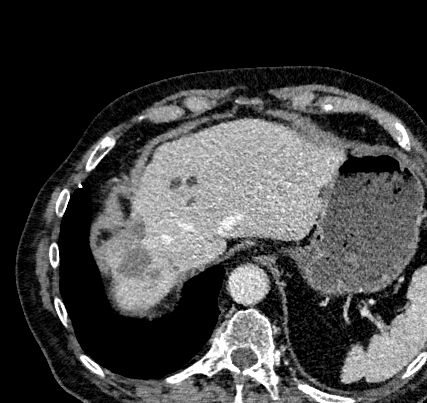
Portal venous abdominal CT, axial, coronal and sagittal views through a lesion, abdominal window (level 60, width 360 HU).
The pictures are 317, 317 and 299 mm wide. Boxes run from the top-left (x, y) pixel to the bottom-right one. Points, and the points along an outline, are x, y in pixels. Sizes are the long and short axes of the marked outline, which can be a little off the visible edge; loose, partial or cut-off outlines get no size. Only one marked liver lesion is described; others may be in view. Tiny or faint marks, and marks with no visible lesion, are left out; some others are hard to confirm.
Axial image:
Hypoattenuating, poorly enhancing lesion in the liver, about 32 x 25 mm. It measures about 60 HU against about 125 HU in the liver around it. It is well circumscribed. Its outline runs through 136,246 144,248 148,252 152,262 159,268 160,275 157,278 129,277 119,272 118,267 123,253.
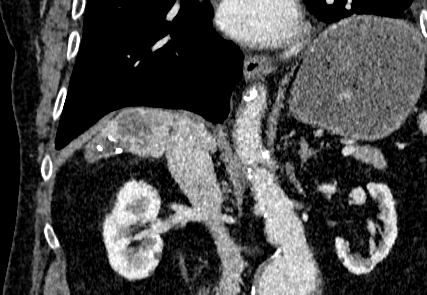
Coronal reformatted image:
33 x 29 mm. Outline: 130,110 147,110 148,112 153,113 160,121 159,126 155,127 151,134 148,136 149,143 147,146 139,146 133,140 123,138 117,132 118,120 121,116 129,112.
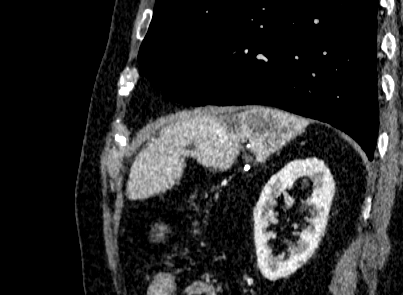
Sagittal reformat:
It lies at (264, 125).
Impression: Hypoattenuating, poorly enhancing lesion in the liver.